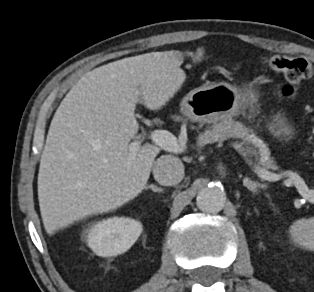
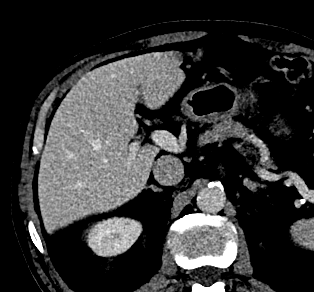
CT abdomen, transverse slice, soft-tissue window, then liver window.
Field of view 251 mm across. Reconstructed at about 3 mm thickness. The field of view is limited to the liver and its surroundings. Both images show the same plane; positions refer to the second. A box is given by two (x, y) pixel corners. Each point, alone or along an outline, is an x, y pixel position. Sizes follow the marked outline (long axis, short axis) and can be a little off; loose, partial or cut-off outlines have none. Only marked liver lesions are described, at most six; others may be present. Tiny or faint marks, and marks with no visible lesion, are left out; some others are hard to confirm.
Description: Hypoattenuating lesion in the left hepatic lobe, about 9 x 6 mm. Its bounding box is (174, 52)-(183, 60).
IMPRESSION: Hypoattenuating lesion, 9 mm, in the left hepatic lobe.